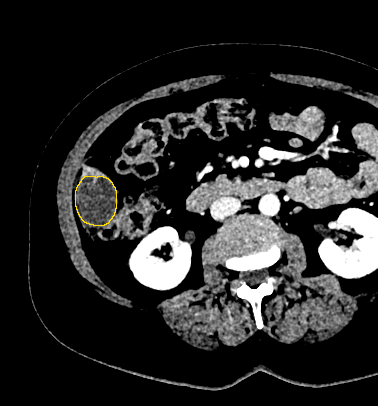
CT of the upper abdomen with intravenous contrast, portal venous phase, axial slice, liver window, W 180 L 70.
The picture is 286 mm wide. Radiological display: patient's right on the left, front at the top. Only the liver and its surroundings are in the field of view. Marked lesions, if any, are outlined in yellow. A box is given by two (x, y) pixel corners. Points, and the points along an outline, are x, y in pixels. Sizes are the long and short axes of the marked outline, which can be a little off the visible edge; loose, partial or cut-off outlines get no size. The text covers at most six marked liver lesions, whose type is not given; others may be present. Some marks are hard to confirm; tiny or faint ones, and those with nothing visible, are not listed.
On this image: There is a mass in the right liver lobe, measuring about 38 x 32 mm.
IMPRESSION: Mass in the right liver lobe, 3.8 cm on this slice.